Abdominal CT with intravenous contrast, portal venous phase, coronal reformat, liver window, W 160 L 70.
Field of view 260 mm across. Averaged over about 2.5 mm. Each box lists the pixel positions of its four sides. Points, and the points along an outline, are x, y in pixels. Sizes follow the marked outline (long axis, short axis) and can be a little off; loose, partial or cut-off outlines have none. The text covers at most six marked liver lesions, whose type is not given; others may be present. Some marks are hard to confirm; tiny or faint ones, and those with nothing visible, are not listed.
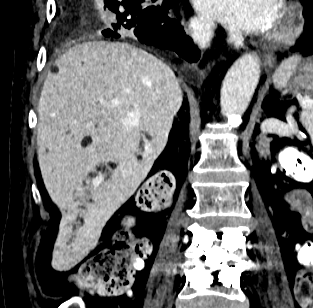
Findings: This plane shows three marked liver lesions. (1) 11 by 9 mm hypoattenuating lesion in the right lobe, within left=81, top=136, right=91, bottom=146. (2) 7 mm hypoattenuating lesion in the right lobe, within left=51, top=65, right=57, bottom=72. (3) 4 mm hypoattenuating lesion in the right hepatic lobe, within left=46, top=148, right=48, bottom=152. Lesions 2 and 3 are too small to characterize. Lesion 1 is hypoattenuating to the liver parenchyma by about 80 HU (15 versus 95 HU). It is well defined.
Impression: Three liver lesions in the right lobe, the largest 1.1 cm on this plane. All are hypoattenuating to the liver.